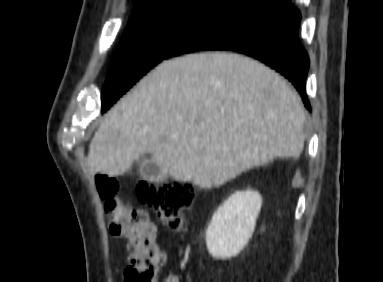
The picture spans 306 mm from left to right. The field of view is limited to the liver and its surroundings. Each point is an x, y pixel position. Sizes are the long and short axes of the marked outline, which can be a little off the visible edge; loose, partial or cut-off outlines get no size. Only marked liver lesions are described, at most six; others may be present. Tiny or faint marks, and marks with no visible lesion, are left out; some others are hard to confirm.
CT of the liver with intravenous contrast, portal venous phase, sagittal reconstruction, soft-tissue window, W 400 L 50.
On this image: This plane shows at least two marked liver lesions. (1) 1.1 x 0.9 cm hypoattenuating focal lesion in the right hepatic lobe, posteriorly, at (266, 93). (2) Hypoattenuating focal lesion, in the right lobe, at (161, 140). Lesion 1 measures about 70 HU against about 95 HU in the liver around it.
Conclusion: Multiple liver lesions in the right lobe.